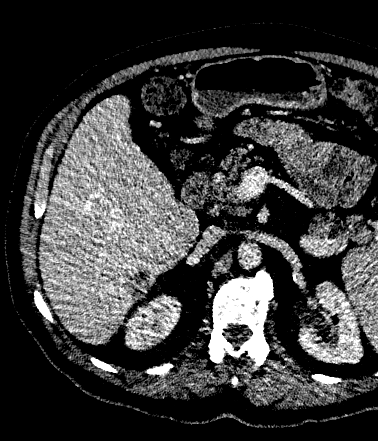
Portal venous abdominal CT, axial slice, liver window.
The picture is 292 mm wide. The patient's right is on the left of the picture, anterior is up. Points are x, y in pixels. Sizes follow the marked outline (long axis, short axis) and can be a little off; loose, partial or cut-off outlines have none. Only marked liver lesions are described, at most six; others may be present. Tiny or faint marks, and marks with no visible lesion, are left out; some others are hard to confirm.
Rounded hypoattenuating, poorly enhancing focal lesion in the right liver lobe, posteriorly, subcapsular, about 20 x 17 mm. It measures about 50 HU against about 105 HU in the liver around it.